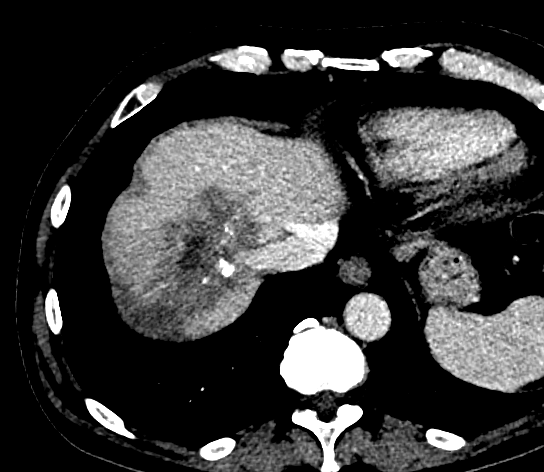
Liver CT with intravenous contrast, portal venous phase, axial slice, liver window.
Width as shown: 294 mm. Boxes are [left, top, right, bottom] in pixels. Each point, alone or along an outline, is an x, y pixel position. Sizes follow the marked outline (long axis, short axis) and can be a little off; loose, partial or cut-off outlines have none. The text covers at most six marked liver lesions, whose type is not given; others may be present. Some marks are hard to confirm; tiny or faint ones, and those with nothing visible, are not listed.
On this image: There is a large hypoattenuating lesion mainly in the right lobe. It measures about 60 HU against about 100 HU in the liver around it. It is heterogeneous, ranging from about 30 to 100 HU. It contains markedly hyperattenuating material (over 500 HU) at (226, 271). Location on the image: (200, 261).
Impression: Large hypoattenuating lesion mainly in the right lobe on this slice.